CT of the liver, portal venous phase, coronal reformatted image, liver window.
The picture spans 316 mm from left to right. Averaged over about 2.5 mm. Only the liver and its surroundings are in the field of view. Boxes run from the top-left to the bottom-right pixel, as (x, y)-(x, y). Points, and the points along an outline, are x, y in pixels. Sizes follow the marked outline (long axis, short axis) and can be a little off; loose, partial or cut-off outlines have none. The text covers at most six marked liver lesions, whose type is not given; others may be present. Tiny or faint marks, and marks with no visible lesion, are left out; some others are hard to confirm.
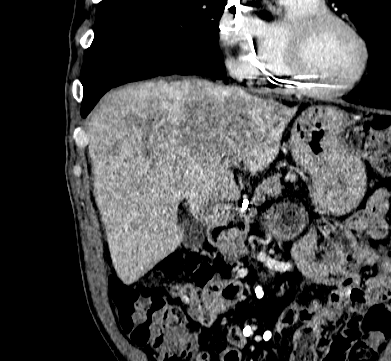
FINDINGS: A large mildly hypoattenuating lesion is seen mainly in the left lobe. It measures about 65 HU against about 80 HU in the liver around it. It may consist of adjoining lesions. Location on the image: (208, 121).
Summary: Large mildly hypoattenuating lesion mainly in the left lobe.